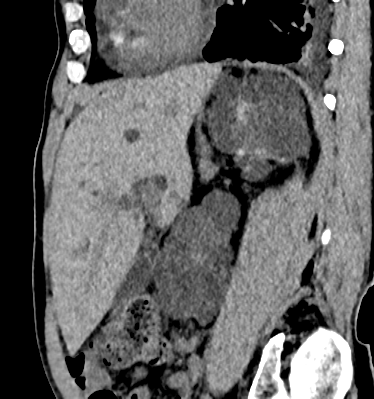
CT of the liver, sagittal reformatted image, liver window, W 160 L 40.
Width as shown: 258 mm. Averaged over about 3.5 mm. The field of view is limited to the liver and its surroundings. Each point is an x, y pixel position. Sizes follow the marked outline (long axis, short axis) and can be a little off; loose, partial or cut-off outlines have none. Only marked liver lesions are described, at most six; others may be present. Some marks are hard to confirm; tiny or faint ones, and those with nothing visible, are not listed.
FINDINGS: There is a hypoattenuating lesion in the liver, measuring about 10 by 9 mm. Its attenuation is about 10 HU; the adjacent liver is about 60 HU. Position: (131, 135).
Conclusion: Hypoattenuating lesion in the liver, 1.0 cm on this plane.